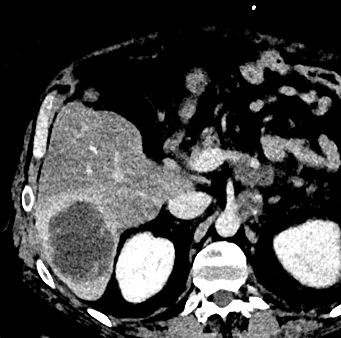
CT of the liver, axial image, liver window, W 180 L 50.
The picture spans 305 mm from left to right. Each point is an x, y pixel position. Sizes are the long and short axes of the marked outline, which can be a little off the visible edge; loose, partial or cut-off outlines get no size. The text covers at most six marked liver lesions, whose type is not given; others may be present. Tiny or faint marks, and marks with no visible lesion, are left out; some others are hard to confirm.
FINDINGS: Hypoattenuating mass lesion in the right hepatic lobe, about 7.2 x 5.7 cm. It measures about 25 HU against about 80 HU in the liver around it.
IMPRESSION: Hypoattenuating mass lesion in the right hepatic lobe, up to 7.2 cm here.